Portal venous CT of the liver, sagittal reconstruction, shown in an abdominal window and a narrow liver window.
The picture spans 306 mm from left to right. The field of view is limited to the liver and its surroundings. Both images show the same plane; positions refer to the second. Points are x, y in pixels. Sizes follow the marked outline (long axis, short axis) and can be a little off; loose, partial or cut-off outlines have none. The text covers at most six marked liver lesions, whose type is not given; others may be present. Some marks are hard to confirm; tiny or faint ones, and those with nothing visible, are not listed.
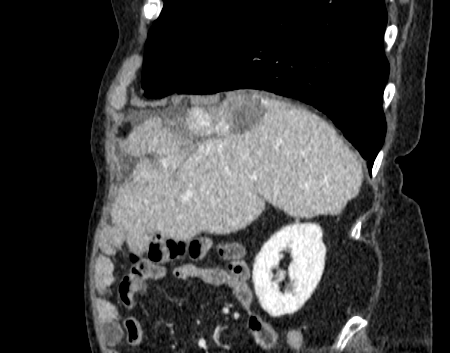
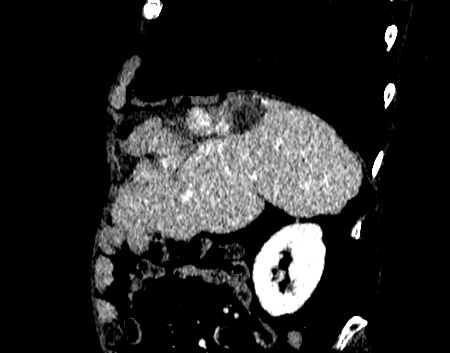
A round hypoattenuating lesion is seen in the right liver lobe; it measures about 2.8 x 2.4 cm on this plane. Its attenuation is about 50 HU; the adjacent liver is about 120 HU. It is partially enhancing, ranging from about 20 to 80 HU.